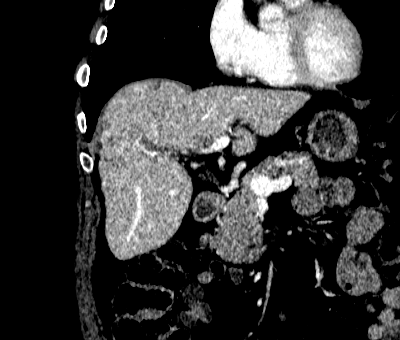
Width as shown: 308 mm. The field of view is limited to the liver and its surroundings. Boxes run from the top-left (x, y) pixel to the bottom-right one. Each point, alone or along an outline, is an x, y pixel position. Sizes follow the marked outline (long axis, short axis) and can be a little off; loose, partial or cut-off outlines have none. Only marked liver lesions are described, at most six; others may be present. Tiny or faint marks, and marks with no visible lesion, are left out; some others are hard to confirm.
CT of the upper abdomen with intravenous contrast, portal venous phase, coronal reformatted image, narrow liver window (level 100, width 200 HU).
FINDINGS: This plane shows a hypoattenuating lesion in the right hepatic lobe, subcapsular. Its attenuation is about 95 HU; the adjacent liver is about 120 HU. It lies at (154, 84).
Conclusion: Hypoattenuating lesion in the right hepatic lobe.